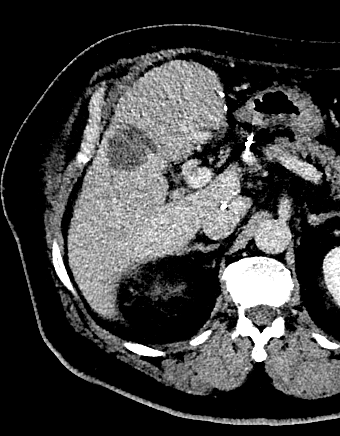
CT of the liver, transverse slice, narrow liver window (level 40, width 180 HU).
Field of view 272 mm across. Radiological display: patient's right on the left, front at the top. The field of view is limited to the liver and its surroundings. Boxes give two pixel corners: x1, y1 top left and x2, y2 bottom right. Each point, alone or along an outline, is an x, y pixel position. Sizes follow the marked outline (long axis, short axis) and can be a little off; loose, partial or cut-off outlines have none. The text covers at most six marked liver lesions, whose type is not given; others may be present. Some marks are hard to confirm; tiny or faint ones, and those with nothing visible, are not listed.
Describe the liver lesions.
A round hypoattenuating focal lesion is seen mostly in the right hepatic lobe. This slice passes near its lower end.
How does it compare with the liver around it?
Its attenuation is about 20 HU; the adjacent liver is about 65 HU.
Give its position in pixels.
It lies at (126, 148).